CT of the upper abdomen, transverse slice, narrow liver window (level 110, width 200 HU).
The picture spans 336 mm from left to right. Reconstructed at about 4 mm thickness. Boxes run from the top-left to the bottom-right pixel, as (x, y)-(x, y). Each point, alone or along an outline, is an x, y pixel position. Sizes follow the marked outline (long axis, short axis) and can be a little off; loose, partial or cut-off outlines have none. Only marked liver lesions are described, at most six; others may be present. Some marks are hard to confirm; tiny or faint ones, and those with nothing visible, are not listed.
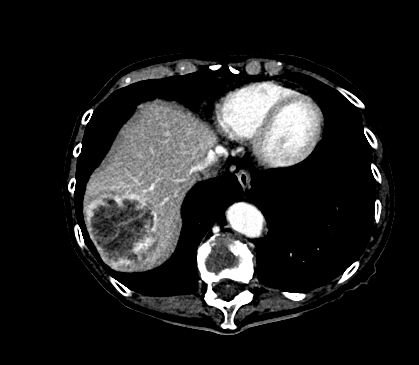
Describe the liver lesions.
Hypoattenuating lesion in the right liver lobe, abutting the liver capsule.
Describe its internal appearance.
Its attenuation is about 60 HU; the adjacent liver is about 130 HU. Its attenuation is heterogeneous, from about 35 to 100 HU.
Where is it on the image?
Location on the image: (118, 228).